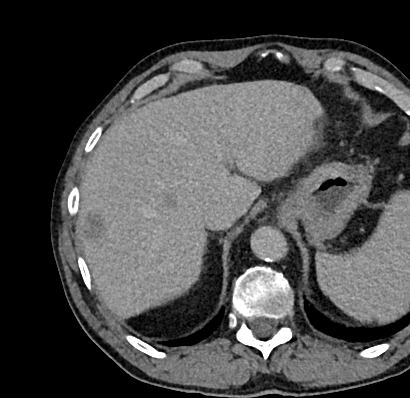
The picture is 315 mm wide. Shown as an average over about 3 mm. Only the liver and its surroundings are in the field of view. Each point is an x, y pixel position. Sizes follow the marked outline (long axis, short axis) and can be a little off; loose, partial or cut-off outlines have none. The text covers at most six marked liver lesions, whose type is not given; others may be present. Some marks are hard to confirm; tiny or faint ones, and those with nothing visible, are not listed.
CT of the upper abdomen, axial image, soft-tissue window, W 360 L 60.
Description: Two marked liver lesions are seen on this slice. (1) Hypoattenuating lesion, 24 by 20 mm, in the right hepatic lobe, at (94, 229). (2) 14 by 11 mm hypoattenuating focal lesion in the right lobe, at (169, 199). Lesion 1 measures about 50 HU against about 85 HU in the liver around it.
Summary: Multiple liver lesions in the right lobe, up to 2.4 cm here.